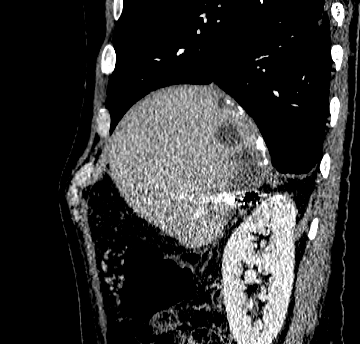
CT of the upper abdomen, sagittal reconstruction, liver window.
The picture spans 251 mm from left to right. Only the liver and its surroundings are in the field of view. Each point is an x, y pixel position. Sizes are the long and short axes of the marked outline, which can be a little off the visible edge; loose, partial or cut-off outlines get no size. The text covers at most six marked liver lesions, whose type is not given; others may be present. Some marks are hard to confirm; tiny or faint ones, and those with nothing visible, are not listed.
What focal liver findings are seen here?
This plane shows three marked areas, which belong to two liver lesions. (1a) Hypoattenuating part, 32 x 26 mm, in the right hepatic lobe, posteriorly, at (250, 170). (1b) 20 x 17 mm hypoattenuating part in the right lobe, posteriorly, at (227, 134). (2) Hypoattenuating lesion, 5 mm, in the right lobe, toward the back, at (222, 101). At this size, lesion 2 is too small to characterize.
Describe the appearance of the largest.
Part 1a measures about 50 HU against about 85 HU in the liver around it.